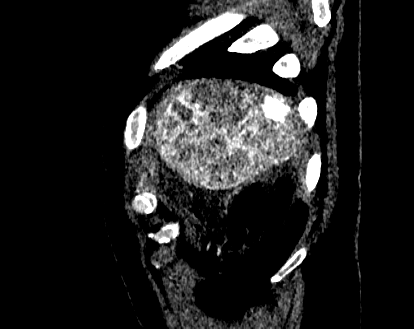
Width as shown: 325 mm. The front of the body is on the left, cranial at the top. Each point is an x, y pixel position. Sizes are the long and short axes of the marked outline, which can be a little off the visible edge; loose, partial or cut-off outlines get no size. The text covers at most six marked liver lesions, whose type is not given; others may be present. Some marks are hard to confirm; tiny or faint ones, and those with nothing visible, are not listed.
CT abdomen with intravenous contrast, portal venous phase, sagittal reconstruction, liver window.
A large heterogeneous mass is seen in the right lobe. Its outline is notched, as when neighboring lesions touch. It contains markedly hyperattenuating material (over 500 HU). It lies at (246, 126).